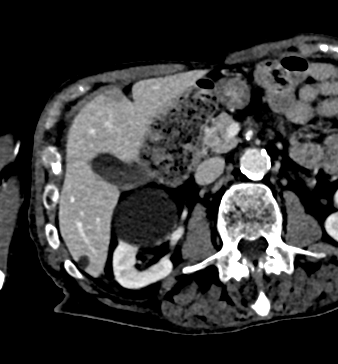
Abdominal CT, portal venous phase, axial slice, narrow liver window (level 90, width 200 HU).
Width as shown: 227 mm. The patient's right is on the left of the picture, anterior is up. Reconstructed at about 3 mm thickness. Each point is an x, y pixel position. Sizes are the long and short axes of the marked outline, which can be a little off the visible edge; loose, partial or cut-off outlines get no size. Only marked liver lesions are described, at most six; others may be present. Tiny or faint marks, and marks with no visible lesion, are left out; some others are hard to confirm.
Two marked liver lesions are seen on this slice. (1) Hypoattenuating lesion in the right lobe, toward the front, at (113, 96). (2) Hypoattenuating lesion, 8 mm, in the right liver lobe, posteriorly, at (83, 260). Lesion 1's attenuation is about 85 HU; the adjacent liver is about 110 HU.